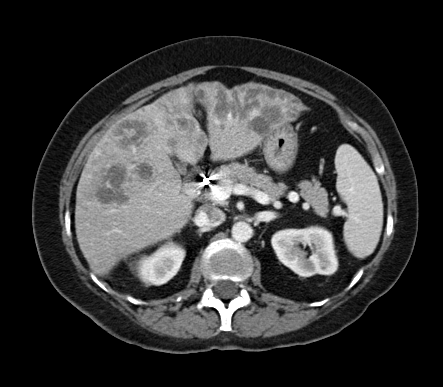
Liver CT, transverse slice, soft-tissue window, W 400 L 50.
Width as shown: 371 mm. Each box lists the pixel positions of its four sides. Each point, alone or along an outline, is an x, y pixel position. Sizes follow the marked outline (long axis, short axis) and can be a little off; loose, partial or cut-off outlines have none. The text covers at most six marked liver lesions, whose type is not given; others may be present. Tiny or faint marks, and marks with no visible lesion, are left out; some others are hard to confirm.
Findings: One marked liver lesion appears as four separate parts on this slice. (1a) 93 by 43 mm hypoattenuating part in the left lobe, outline (203, 82) (219, 82) (228, 89) (250, 83) (276, 87) (288, 94) (298, 106) (298, 109) (293, 117) (285, 116) (271, 132) (261, 135) (249, 128) (245, 121) (230, 116) (223, 119) (218, 118) (214, 114) (213, 107) (198, 99) (190, 90) (191, 86). (1b) Large lobulated hypoattenuating part, in the right lobe, at (111, 186). (1c) Hypoattenuating part, in the liver, at (180, 116). (1d) Ovoid hypoattenuating part, 32 by 24 mm, in the liver, outline (124, 119) (143, 121) (148, 125) (149, 128) (148, 134) (138, 143) (128, 149) (122, 149) (118, 147) (115, 144) (113, 135) (114, 126) (119, 121). Part 1a measures about 60 HU against about 105 HU in the liver around it. Its attenuation is heterogeneous, from about 20 to 115 HU.